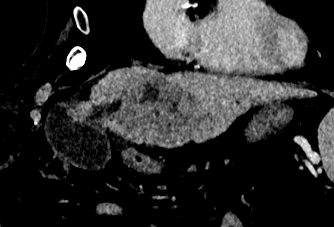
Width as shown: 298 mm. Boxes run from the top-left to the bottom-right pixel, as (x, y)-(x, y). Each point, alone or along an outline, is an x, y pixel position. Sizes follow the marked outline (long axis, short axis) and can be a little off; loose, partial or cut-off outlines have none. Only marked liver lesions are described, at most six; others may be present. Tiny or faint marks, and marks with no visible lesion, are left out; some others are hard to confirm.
CT of the upper abdomen, portal venous phase, coronal reconstruction, liver window, W 180 L 100.
On this image: Large hypoattenuating lesion in the liver. It is hypoattenuating to the liver parenchyma by about 20 HU (75 versus 95 HU). It enhances only in part, measuring from about 30 to 95 HU. Location on the image: (158, 112).
Impression: Large hypoattenuating lesion in the liver.